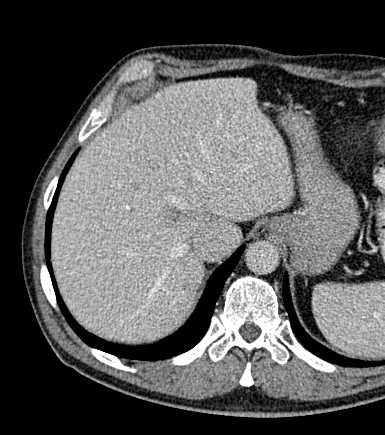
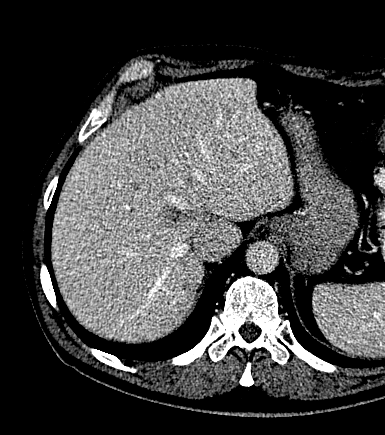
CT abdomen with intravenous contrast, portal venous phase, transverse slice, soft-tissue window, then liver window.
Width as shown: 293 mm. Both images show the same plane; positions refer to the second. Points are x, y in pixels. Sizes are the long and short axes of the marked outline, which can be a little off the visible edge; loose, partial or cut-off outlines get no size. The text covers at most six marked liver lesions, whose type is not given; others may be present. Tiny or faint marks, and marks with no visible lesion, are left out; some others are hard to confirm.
Description: This slice shows a hypoattenuating lesion in the liver, about 1.4 x 1.3 cm. Its attenuation is about 70 HU; the adjacent liver is about 110 HU. Location on the image: (171, 215).
Impression: Hypoattenuating lesion in the liver, up to 1.4 cm here.